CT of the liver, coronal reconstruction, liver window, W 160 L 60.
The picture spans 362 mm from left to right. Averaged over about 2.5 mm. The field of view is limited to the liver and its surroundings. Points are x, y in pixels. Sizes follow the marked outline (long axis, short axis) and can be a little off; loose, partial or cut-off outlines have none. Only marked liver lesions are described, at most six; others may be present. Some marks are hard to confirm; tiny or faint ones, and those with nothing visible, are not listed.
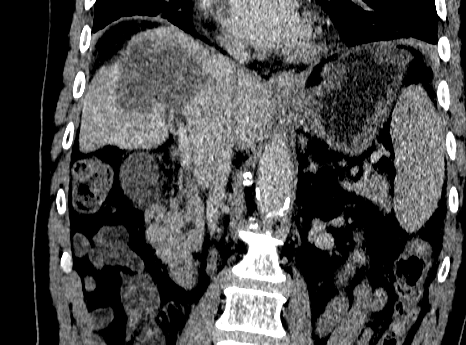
On this image: Hypoattenuating mass lesion in the right hepatic lobe, about 7.2 x 5.6 cm. It measures about 40 HU against about 70 HU in the liver around it.
Conclusion: Hypoattenuating mass lesion, 7.2 cm, in the right hepatic lobe.